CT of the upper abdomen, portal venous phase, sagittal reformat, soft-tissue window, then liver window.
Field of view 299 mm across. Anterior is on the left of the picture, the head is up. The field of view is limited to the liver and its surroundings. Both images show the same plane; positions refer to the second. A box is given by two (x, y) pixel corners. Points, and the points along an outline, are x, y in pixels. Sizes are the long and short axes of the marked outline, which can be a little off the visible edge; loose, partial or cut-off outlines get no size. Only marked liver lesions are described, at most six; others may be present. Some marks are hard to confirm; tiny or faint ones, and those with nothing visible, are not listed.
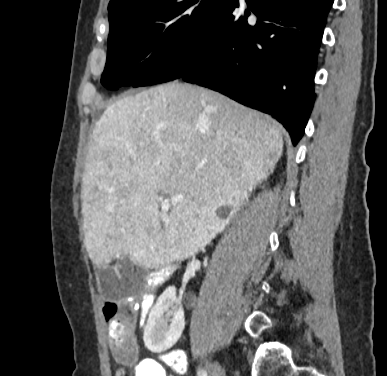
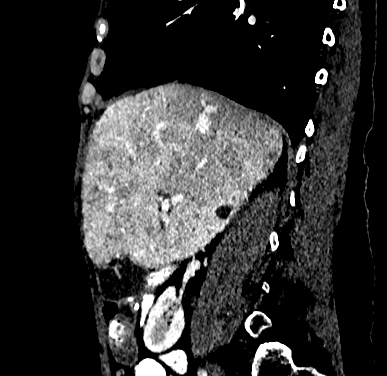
There are at least three marked areas on this plane; they are parts of at least two liver lesions. (1) Faintly hypoattenuating focal lesion, in the liver, at (229, 157). (2a) Rounded hypoattenuating part, in the liver, at (223, 212). This plane passes near its edge. (2b) Hypoattenuating part in the liver, at (270, 156). Only its margin lies in this plane. Lesion 1 measures about 105 HU against about 115 HU in the liver around it.